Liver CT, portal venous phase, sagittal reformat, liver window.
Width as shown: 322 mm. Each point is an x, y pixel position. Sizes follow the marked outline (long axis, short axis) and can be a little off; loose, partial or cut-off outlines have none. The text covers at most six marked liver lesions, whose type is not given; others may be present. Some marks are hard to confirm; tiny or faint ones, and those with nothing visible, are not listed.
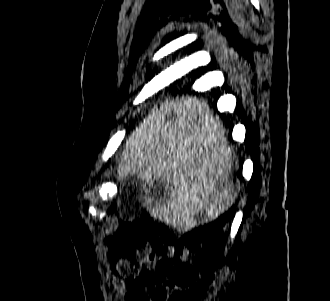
Three focal liver lesions are marked on this plane. (1) Poorly enhancing, hypoattenuating mass lesion, in the right lobe, at (157, 193). (2) Rounded hypoattenuating lesion, 1.2 x 1.1 cm, in the right liver lobe, at (200, 215). (3) 0.8 x 0.6 cm hypoattenuating lesion in the right lobe, at (171, 117). At this size, lesion 3 is too small to characterize. Lesion 1 is hypoattenuating to the liver parenchyma by about 35 HU (40 versus 75 HU).